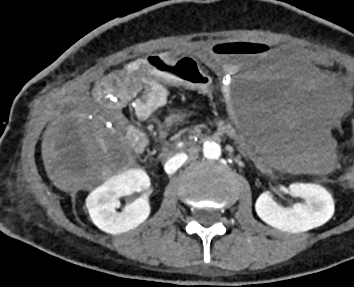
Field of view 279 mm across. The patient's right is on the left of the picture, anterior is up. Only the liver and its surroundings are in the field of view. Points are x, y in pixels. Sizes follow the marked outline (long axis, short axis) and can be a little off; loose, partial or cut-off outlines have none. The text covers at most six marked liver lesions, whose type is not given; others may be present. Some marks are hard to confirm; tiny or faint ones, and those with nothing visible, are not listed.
Portal venous liver CT, axial slice, soft-tissue window.
A large ovoid lesion is seen in the right lobe. It is larger on the slices above. It enhances only in part, measuring from about 20 to 65 HU. Position: (72, 157).